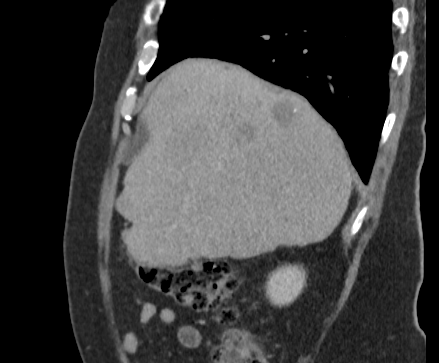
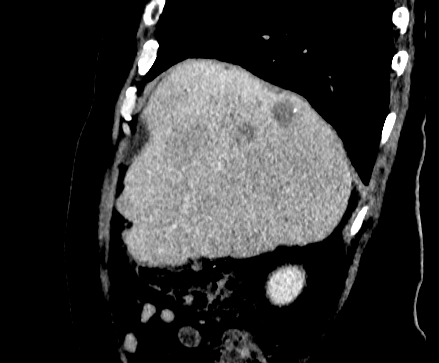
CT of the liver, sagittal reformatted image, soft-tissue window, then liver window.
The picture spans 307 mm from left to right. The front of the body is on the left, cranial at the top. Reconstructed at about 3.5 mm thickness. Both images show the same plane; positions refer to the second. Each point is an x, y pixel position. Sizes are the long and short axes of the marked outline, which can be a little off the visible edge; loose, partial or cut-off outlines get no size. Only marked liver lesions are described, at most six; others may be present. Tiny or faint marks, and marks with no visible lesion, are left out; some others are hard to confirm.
Description: At least three marked liver lesions are seen on this plane. (1) Slightly hypoattenuating mass in the right lobe, at (188, 139). (2) Rounded hypoattenuating lesion, 22 by 18 mm, in the right liver lobe, toward the back, at (284, 112). (3) 16 by 15 mm rounded hypoattenuating focal lesion in the right hepatic lobe, at (244, 133). Lesion 1 is hypoattenuating to the liver parenchyma by about 10 HU (75 versus 85 HU).
Impression: Multiple liver lesions in the right lobe. All are hypoattenuating to the liver.